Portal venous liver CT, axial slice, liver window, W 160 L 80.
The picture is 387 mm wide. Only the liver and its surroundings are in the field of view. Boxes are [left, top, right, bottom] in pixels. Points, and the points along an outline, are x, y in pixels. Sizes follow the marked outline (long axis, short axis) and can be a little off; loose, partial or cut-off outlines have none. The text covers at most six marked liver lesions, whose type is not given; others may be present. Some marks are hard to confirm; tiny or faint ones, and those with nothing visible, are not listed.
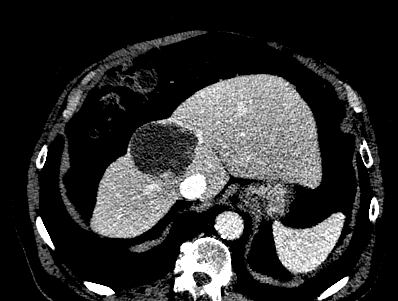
Description: This slice shows an oval hypoattenuating lesion in the liver, subcapsular, about 67 by 51 mm. It measures about 25 HU against about 100 HU in the liver around it. It is well defined. It lies within [130, 123, 197, 175].
Summary: Oval hypoattenuating lesion in the liver, up to 6.7 cm here.